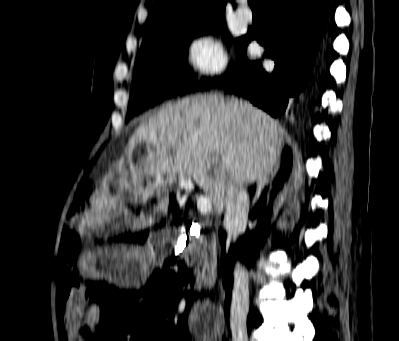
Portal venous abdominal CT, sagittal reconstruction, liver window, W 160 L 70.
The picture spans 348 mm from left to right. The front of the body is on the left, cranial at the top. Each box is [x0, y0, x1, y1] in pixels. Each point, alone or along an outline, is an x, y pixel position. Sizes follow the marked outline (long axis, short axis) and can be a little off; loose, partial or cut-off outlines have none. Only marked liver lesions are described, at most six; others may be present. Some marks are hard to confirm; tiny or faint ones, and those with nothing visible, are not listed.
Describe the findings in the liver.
One marked liver lesion appears as at least four separate parts on this plane. (1a) Large hypoattenuating part, in the left lobe, at (138, 166). (1b) 2.1 x 1.2 cm hypoattenuating part in the liver, outline 216,157 219,157 220,160 220,168 218,172 218,177 216,177 215,179 211,179 210,177 207,177 206,169 208,168 212,160 216,159. (1c) Hypoattenuating part, in the left lobe, at (78, 221). (1d) 0.8 cm hypoattenuating part in the left lobe, outline 169,149 174,149 174,156 168,156 167,152 169,151.
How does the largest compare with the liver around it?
Part 1a measures about 45 HU against about 75 HU in the liver around it. It is partially enhancing, ranging from about 20 to 75 HU. It could be a cluster of lesions or two adjacent lesions that have merged.